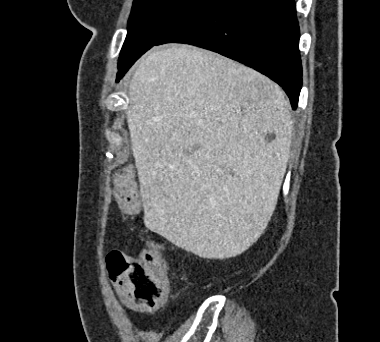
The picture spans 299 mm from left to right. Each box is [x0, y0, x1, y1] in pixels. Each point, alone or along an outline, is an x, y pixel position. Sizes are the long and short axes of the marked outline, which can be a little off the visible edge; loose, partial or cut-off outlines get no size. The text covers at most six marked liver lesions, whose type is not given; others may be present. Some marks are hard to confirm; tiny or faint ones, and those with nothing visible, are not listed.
Portal venous abdominal CT, sagittal reconstruction, soft-tissue window.
Findings: Two focal liver lesions are marked on this plane. (1) 1.0 x 0.8 cm hypoattenuating lesion in the right lobe, toward the back, within [265, 132, 275, 142]. (2) Hypoattenuating focal lesion in the right hepatic lobe, at (197, 147). Only its margin lies in this plane. Lesion 1 measures about 5 HU against about 105 HU in the liver around it. Its margin is well defined.
Summary: Two liver lesions in the right lobe on this plane.